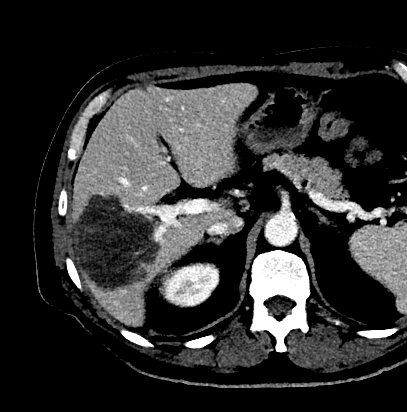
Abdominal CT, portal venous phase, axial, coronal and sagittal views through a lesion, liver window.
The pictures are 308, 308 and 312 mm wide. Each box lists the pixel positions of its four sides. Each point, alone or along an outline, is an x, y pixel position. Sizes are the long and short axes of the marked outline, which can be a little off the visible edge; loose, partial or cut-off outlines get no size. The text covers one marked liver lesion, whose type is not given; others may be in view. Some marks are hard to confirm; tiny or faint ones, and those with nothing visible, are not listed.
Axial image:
A round hypoattenuating lesion is seen in the right lobe; it measures about 7.4 x 6.7 cm on this slice. It measures about 30 HU against about 90 HU in the liver around it. Its edge follows (94, 195) (105, 197) (114, 196) (128, 211) (139, 213) (154, 222) (155, 228) (153, 237) (158, 244) (158, 250) (154, 260) (145, 267) (146, 276) (142, 280) (113, 289) (102, 288) (93, 283) (82, 272) (73, 258) (70, 249) (70, 230) (72, 225) (83, 211) (88, 200).
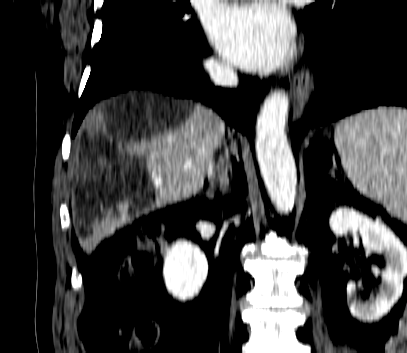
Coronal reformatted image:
Position: (107, 180).
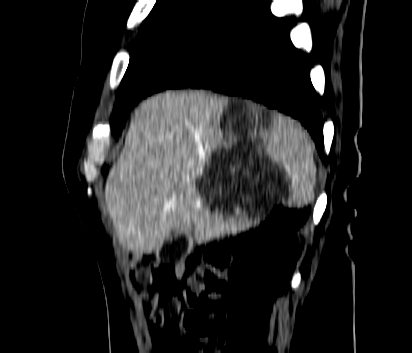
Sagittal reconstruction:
Position: (240, 181).
IMPRESSION: Round hypoattenuating lesion in the right lobe.